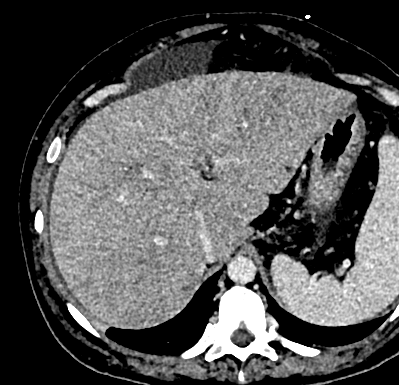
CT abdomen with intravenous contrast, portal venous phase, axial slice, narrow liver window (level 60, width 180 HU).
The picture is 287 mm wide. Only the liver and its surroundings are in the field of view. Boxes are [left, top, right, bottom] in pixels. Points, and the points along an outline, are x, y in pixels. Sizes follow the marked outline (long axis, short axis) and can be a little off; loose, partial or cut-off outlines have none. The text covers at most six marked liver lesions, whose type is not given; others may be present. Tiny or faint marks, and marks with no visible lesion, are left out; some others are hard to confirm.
Hypoattenuating lesion in the left liver lobe, about 6 mm. At this size it is too small to characterize. It lies within [285, 165, 292, 172].